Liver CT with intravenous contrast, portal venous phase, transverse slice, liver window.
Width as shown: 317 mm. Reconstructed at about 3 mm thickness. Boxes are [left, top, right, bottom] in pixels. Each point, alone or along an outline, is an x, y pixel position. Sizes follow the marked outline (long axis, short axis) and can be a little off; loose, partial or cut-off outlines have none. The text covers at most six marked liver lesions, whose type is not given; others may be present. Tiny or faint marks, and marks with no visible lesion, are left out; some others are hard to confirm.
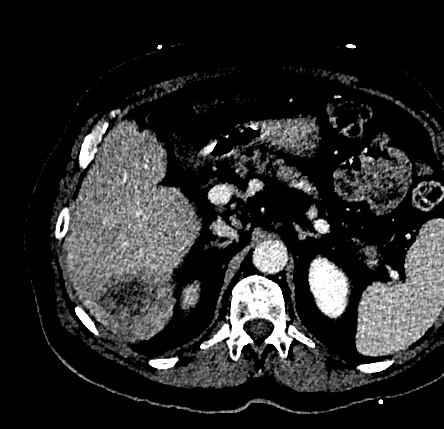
- Findings: Poorly enhancing, hypoattenuating lesion in the right hepatic lobe, toward the back.
- Appearance: Its attenuation is about 45 HU; the adjacent liver is about 75 HU.
- Position: (124, 300).
- Impression: Poorly enhancing, hypoattenuating lesion in the right hepatic lobe.